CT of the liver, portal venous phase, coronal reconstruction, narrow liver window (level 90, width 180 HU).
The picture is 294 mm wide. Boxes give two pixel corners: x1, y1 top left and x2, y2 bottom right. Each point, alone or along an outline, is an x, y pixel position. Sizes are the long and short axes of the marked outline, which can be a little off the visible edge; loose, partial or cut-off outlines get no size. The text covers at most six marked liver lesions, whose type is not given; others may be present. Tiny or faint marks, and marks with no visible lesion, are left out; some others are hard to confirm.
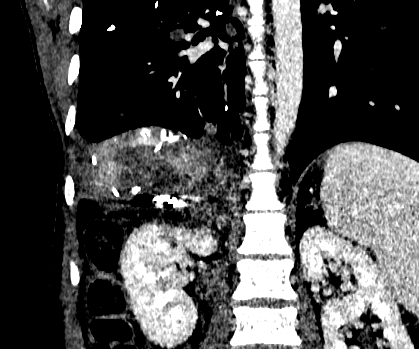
Description: There is a hypoattenuating mass lesion in the right liver lobe, measuring about 56 x 35 mm. It measures about 50 HU against about 90 HU in the liver around it. Its attenuation is heterogeneous, from about 15 to 80 HU. It contains markedly hyperattenuating material (over 1000 HU) at (134, 188). Position: x1=114 y1=144 x2=188 y2=192.
Summary: Hypoattenuating mass lesion, 5.6 cm, in the right liver lobe.